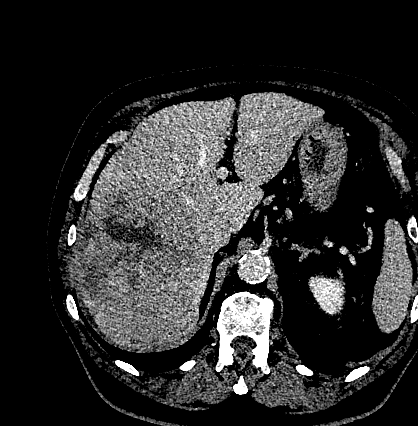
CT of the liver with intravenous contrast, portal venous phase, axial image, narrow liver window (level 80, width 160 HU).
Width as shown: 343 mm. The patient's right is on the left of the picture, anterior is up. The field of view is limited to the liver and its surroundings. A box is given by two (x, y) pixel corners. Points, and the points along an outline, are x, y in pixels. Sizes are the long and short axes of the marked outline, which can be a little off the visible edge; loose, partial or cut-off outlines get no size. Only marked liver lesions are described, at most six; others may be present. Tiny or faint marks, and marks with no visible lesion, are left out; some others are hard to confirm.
On this image: Oval heterogeneously enhancing mass lesion mostly in the right hepatic lobe, about 129 x 99 mm. Outline: (134, 179) (171, 191) (176, 195) (184, 204) (191, 230) (198, 239) (203, 254) (199, 288) (190, 310) (173, 327) (152, 334) (137, 334) (123, 330) (102, 314) (89, 286) (84, 268) (86, 257) (80, 244) (82, 225) (103, 203) (104, 196) (119, 188) (124, 182).
Impression: Oval heterogeneously enhancing mass lesion mostly in the right hepatic lobe, up to 12.9 cm here.